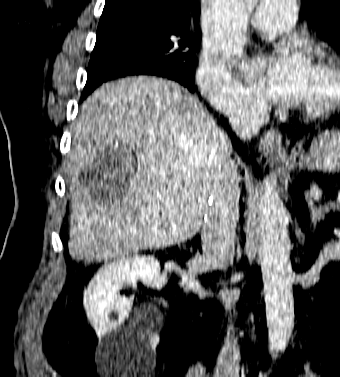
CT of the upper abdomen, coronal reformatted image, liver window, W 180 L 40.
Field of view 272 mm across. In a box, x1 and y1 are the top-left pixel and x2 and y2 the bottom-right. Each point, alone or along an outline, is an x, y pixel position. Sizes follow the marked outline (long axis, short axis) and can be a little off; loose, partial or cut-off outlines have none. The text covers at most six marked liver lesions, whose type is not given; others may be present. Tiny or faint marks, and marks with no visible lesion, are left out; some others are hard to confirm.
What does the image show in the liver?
This plane shows a hypoattenuating lesion in the right hepatic lobe.
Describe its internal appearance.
It measures about 25 HU against about 55 HU in the liver around it.
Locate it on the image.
Location on the image: (107, 178).